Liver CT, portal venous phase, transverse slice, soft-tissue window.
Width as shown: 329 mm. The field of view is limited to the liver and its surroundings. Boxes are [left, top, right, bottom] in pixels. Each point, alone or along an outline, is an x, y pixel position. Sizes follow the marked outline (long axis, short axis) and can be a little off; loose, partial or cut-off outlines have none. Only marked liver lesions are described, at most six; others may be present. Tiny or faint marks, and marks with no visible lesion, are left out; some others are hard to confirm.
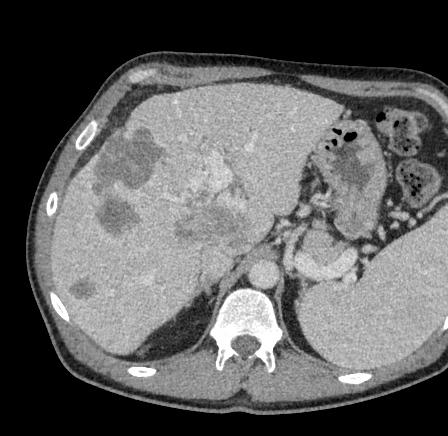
There are three marked areas on this slice; they are parts of two liver lesions. (1a) Poorly enhancing, hypoattenuating part mostly in the right hepatic lobe, 81 by 43 mm overall, within [95, 128, 164, 233]. (1b) Lobulated hypoattenuating part in the liver, at (211, 223). (2) Ovoid poorly enhancing, hypoattenuating focal lesion, in the right hepatic lobe, toward the back, at (82, 289). This slice passes near its upper end. Part 1a is hypoattenuating to the liver parenchyma by about 70 HU (45 versus 115 HU). Its outline is notched, as when neighboring lesions touch.